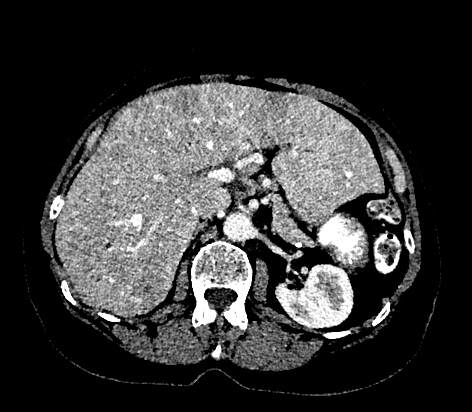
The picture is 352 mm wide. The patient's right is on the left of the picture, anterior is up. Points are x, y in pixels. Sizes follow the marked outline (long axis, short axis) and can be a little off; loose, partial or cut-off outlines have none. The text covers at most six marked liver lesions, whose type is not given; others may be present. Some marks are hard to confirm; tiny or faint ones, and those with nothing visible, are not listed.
Abdominal CT, portal venous phase, transverse slice, liver window.
{"findings": "This slice shows at least three marked liver lesions. (1) Lesion with heterogeneous contrast enhancement in the right lobe, posteriorly, at (150, 285). (2) Round slightly hypoattenuating lesion, 2.5 x 2.3 cm, in the left hepatic lobe, at (186, 102). (3) Hypoattenuating focal lesion, 0.3 cm, in the right liver lobe, at (107, 246). Lesion 3 is too small to characterize.", "impression": "Multiple liver lesions in both lobes."}